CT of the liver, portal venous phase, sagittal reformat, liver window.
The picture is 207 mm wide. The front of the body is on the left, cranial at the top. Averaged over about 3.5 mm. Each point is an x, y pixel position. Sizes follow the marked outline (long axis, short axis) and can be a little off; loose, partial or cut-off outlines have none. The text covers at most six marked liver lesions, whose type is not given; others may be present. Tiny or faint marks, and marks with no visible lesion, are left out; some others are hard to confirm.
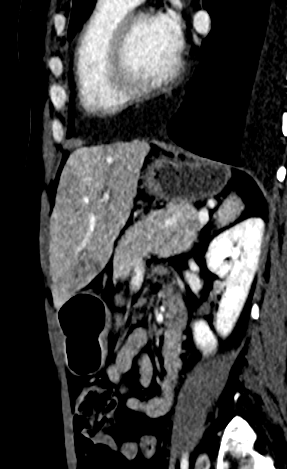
On this image: There is an oval mildly hypoattenuating lesion in the left liver lobe, measuring about 20 x 13 mm. Its attenuation is about 80 HU; the adjacent liver is about 95 HU. Location on the image: (84, 270).
Summary: Oval mildly hypoattenuating lesion in the left liver lobe, 2.0 cm on this plane.